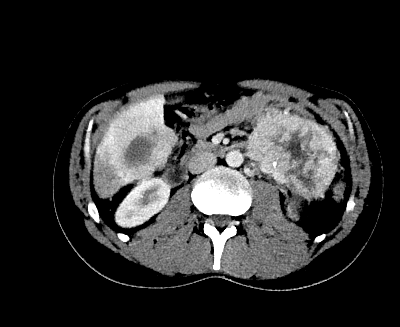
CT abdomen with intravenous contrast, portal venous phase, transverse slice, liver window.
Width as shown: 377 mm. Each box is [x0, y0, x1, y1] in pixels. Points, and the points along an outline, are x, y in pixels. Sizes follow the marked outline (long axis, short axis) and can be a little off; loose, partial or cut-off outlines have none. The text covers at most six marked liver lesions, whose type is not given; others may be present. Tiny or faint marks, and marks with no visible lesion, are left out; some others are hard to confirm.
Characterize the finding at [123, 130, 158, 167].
Lesion in the right liver lobe, about 4.3 x 2.6 cm.
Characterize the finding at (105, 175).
Hypoattenuating lesion in the right hepatic lobe. It is larger on the slices above. Its attenuation is about 65 HU; the adjacent liver is about 90 HU.